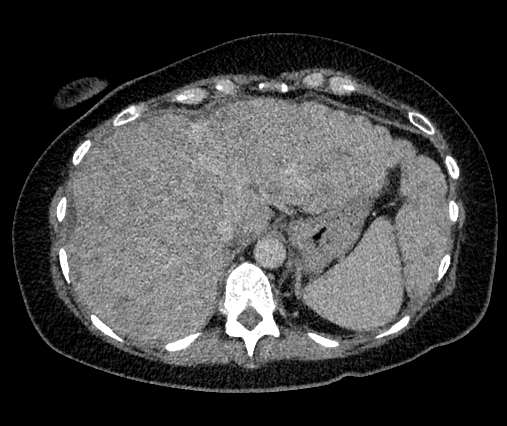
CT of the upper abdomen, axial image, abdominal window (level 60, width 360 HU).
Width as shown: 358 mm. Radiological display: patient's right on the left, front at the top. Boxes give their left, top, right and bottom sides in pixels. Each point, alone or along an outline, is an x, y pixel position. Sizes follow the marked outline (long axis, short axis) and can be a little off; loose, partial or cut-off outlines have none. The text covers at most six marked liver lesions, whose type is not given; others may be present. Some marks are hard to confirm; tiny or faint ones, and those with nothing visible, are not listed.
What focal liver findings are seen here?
At least two marked liver lesions are seen on this slice. (1) 7 by 5 mm hypoattenuating focal lesion in the right liver lobe, toward the back, within left=117, top=298, right=125, bottom=306. (2) Hypoattenuating lesion, 5 mm, in the right lobe, toward the back, within left=75, top=274, right=80, bottom=280. Lesion 2 is too small to characterize.